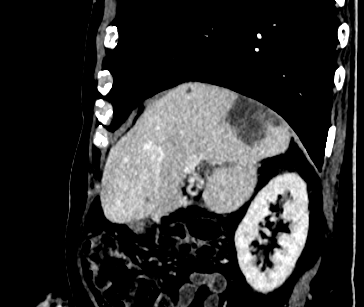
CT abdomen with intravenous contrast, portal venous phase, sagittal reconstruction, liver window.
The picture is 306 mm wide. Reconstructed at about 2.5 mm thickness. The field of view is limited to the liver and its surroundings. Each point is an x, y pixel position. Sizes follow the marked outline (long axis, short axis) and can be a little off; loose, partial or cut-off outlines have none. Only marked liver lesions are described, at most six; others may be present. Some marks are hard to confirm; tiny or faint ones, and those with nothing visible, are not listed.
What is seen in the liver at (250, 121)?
Hypoattenuating, poorly enhancing mass lesion in the right liver lobe, posteriorly, abutting the liver capsule, about 46 x 38 mm. It measures about 45 HU against about 95 HU in the liver around it.
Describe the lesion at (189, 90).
Hypoattenuating lesion in the right liver lobe, about 5 mm. At this size it is too small to characterize.